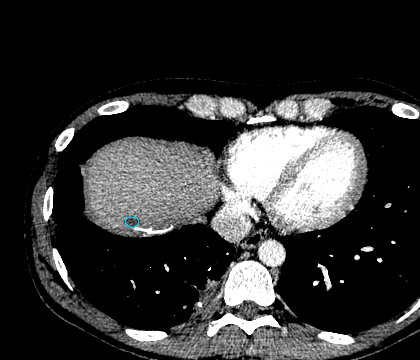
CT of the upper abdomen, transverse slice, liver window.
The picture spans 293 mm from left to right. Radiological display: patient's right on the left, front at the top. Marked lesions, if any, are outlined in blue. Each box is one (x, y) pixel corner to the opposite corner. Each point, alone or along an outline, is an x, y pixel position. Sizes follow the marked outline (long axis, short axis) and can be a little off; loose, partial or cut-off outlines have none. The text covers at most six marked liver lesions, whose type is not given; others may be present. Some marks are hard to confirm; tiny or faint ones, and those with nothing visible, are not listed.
On this image: This slice shows a hypoattenuating focal lesion in the right hepatic lobe, toward the back, about 0.8 x 0.6 cm. It is too small to characterize.
IMPRESSION: Hypoattenuating focal lesion, 8 mm, in the right hepatic lobe.